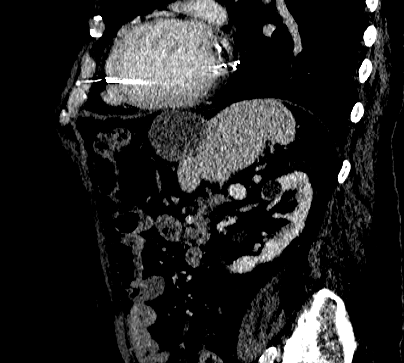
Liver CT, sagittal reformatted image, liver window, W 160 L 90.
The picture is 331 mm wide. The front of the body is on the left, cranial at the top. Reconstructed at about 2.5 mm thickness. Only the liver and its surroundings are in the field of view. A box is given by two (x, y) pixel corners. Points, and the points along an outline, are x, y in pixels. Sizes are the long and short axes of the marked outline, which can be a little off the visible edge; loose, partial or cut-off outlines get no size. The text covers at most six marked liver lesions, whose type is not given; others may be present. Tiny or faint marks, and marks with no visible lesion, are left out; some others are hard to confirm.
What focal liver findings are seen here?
There is a hypoattenuating mass lesion in the left hepatic lobe, measuring about 50 by 41 mm.
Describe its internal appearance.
It measures about 45 HU against about 90 HU in the liver around it.
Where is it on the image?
Outline: (165, 111) (187, 111) (194, 113) (195, 116) (199, 116) (206, 122) (207, 133) (203, 143) (196, 149) (196, 153) (190, 153) (188, 157) (180, 157) (179, 160) (165, 160) (157, 153) (155, 148) (152, 148) (149, 130) (156, 118).